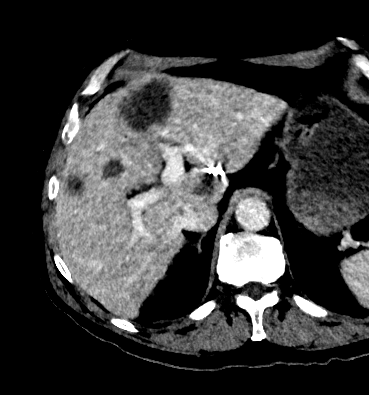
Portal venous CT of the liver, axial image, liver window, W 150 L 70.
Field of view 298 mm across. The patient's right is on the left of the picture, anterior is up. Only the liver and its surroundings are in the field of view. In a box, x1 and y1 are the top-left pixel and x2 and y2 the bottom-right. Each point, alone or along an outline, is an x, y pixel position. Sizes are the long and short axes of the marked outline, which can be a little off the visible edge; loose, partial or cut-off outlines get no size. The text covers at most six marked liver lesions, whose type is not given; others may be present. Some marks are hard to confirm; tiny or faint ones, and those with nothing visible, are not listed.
FINDINGS: Three focal liver lesions are marked on this slice. (1) 48 by 40 mm hypoattenuating lesion in the liver, outline 153,79 165,80 168,82 171,88 169,94 171,110 165,124 153,126 146,131 138,131 129,126 120,116 118,104 120,100 129,91 136,89. (2) Hypoattenuating, poorly enhancing lesion, 19 by 18 mm, in the right lobe, outline 71,174 83,177 84,190 80,195 70,195 65,190 66,179. (3) 19 by 15 mm hypoattenuating focal lesion in the right lobe, outline 110,160 118,160 122,165 123,170 117,177 105,178 103,177 103,167. Lesion 1 is hypoattenuating to the liver parenchyma by about 60 HU (20 versus 80 HU).
Conclusion: Three liver lesions, the largest 4.8 cm on this slice. All are hypoattenuating to the liver.